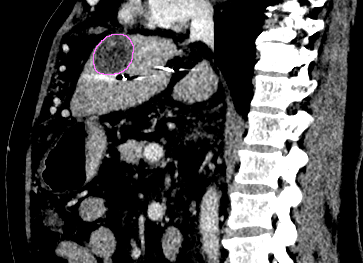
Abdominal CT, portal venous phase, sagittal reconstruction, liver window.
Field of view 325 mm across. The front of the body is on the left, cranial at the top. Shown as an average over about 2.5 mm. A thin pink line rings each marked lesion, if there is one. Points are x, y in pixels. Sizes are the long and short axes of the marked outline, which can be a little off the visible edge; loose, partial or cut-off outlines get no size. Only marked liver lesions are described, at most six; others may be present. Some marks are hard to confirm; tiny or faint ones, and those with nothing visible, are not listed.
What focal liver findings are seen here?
This plane shows a hypoattenuating, poorly enhancing mass lesion in the liver, about 4.0 x 3.2 cm.
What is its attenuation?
It is hypoattenuating to the liver parenchyma by about 50 HU (35 versus 85 HU).